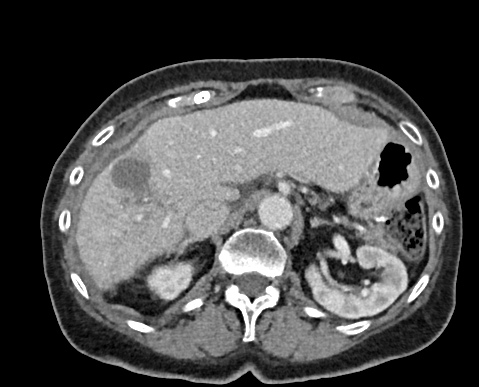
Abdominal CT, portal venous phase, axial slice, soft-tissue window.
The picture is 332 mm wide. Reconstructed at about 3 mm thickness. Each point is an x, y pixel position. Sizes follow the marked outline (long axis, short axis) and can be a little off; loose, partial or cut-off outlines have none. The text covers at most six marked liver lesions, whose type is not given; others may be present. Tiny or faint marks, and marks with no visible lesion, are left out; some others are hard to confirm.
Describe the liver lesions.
There is a rounded hypoattenuating lesion in the right lobe, measuring about 30 by 26 mm.
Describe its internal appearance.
It measures about 40 HU against about 100 HU in the liver around it. Its margin is well defined.